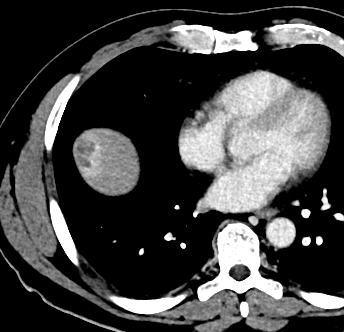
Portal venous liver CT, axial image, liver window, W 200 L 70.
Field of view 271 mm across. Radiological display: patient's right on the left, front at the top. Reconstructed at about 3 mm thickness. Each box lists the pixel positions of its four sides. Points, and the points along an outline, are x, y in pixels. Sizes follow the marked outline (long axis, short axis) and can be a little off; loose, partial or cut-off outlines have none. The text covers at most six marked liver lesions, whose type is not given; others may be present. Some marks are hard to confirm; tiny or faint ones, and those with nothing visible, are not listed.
- Findings: There is a hypoattenuating focal lesion in the right hepatic lobe, abutting the liver capsule, measuring about 21 by 14 mm.
- Appearance: It measures about 65 HU against about 100 HU in the liver around it.
- Position: Its bounding box is left=75, top=141, right=92, bottom=166.
- Impression: Hypoattenuating focal lesion in the right hepatic lobe, up to 2.1 cm here.